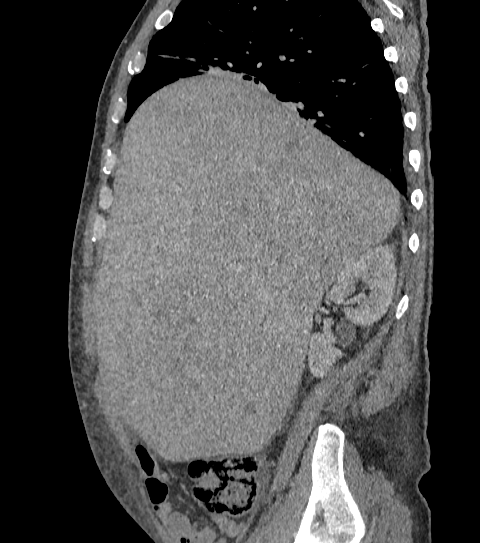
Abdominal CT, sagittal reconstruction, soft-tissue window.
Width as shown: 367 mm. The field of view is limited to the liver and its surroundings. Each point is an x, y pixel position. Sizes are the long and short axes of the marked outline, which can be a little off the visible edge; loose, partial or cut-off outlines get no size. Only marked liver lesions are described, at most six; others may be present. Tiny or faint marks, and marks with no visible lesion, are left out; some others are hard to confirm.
At least three marked liver lesions are seen on this plane. (1) Round hypoattenuating focal lesion, 13 x 12 mm, in the right hepatic lobe, at (246, 408). (2) Round hypoattenuating focal lesion, 11 x 11 mm, in the right lobe, at (292, 142). (3) Hypoattenuating focal lesion in the liver, at (244, 210). Lesion 1 measures about 40 HU against about 65 HU in the liver around it.